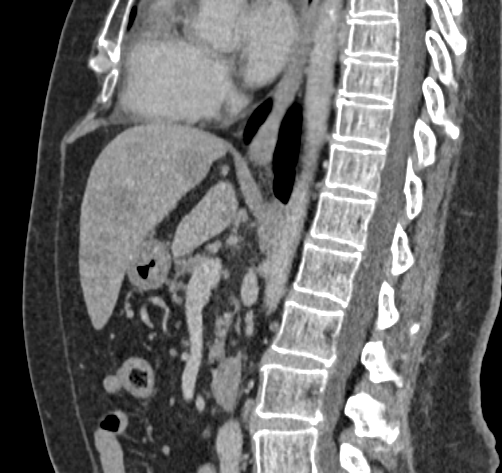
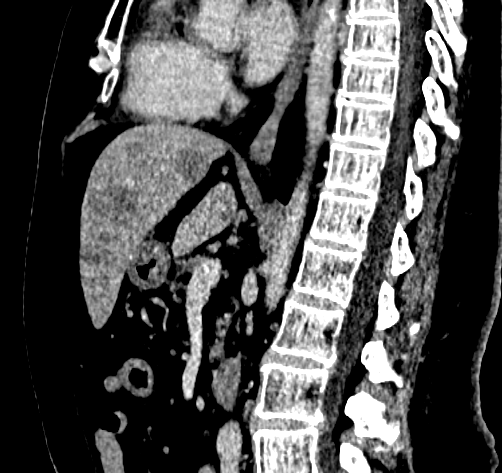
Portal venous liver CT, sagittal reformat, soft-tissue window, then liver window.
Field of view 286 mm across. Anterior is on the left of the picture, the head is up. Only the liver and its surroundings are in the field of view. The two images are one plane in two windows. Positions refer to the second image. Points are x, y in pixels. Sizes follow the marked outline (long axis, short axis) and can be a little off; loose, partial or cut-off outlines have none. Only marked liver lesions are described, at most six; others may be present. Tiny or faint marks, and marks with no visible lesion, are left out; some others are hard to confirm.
- Findings: This plane shows at least two marked liver lesions. (1) Faintly hypoattenuating lesion in the left lobe, at (115, 205). (2) 20 x 19 mm hypoattenuating lesion in the left hepatic lobe, subcapsular, at (190, 164).
- Appearance: Lesion 1 measures about 60 HU against about 75 HU in the liver around it. Its outline is notched, as when neighboring lesions touch.
- Impression: Multiple liver lesions in the left lobe.